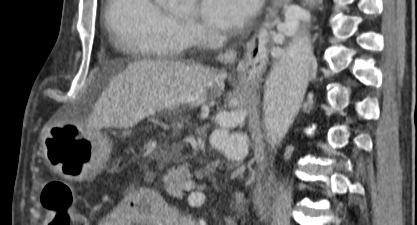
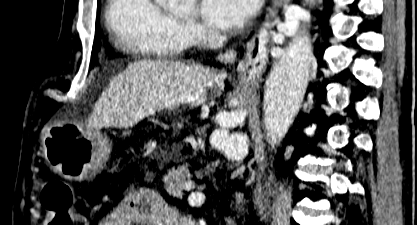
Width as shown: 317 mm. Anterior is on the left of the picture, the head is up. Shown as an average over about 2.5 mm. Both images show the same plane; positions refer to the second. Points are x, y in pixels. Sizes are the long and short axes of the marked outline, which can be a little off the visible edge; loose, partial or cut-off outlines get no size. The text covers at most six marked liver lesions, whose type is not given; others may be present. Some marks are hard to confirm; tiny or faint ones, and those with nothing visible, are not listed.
CT of the liver, sagittal reformat, shown in an abdominal window and a narrow liver window.
There is a rounded hypoattenuating focal lesion in the left hepatic lobe, measuring about 11 x 10 mm. It measures about 30 HU against about 90 HU in the liver around it. Its margin is well defined. It lies at (211, 92).